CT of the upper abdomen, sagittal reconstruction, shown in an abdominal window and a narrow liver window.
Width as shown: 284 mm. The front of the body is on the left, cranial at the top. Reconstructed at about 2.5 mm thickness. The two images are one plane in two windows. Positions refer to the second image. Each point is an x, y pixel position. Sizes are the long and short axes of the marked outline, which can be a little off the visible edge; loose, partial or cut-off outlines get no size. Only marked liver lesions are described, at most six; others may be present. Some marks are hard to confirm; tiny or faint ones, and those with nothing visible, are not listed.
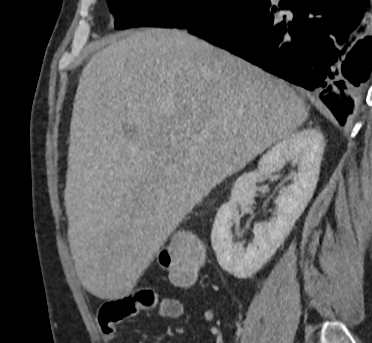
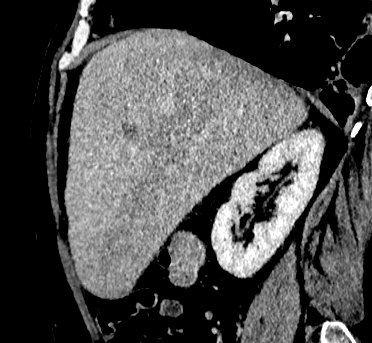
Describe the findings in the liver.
This plane shows at least two marked liver lesions. (1) Lobulated faintly hypoattenuating lesion in the liver, at (146, 186). (2) Hypoattenuating lesion, 12 by 10 mm, in the liver, at (128, 132).
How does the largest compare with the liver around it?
Lesion 1 is hypoattenuating to the liver parenchyma by about 10 HU (55 versus 65 HU). It could be a cluster of lesions or two adjacent lesions that have merged.